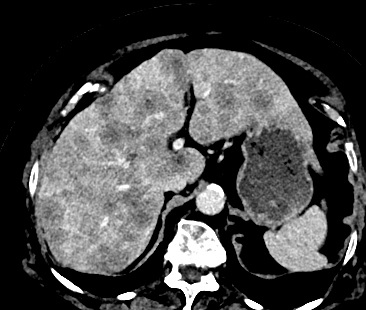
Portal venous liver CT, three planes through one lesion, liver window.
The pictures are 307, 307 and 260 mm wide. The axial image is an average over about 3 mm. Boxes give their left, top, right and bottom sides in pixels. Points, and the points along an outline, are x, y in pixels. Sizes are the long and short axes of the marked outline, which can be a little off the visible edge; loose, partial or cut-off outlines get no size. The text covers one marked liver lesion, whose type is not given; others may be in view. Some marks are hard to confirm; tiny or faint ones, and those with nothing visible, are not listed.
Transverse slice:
This slice shows a hypoattenuating mass in the left lobe. It measures about 70 HU against about 100 HU in the liver around it. It lies at (171, 64).
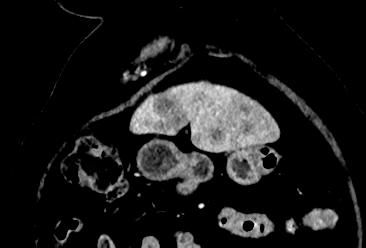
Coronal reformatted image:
33 x 29 mm. Its edge follows (162, 94) (167, 94) (172, 96) (176, 100) (177, 104) (181, 109) (185, 112) (187, 117) (187, 120) (183, 125) (177, 129) (168, 132) (160, 132) (154, 128) (154, 124) (159, 118) (154, 110) (153, 102) (157, 96).
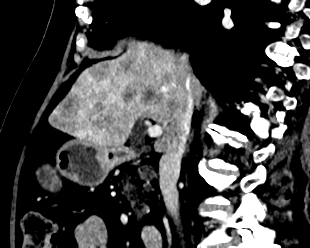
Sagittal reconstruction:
33 x 23 mm. Outline: (70, 94) (75, 95) (79, 102) (79, 110) (77, 114) (77, 129) (74, 132) (68, 132) (60, 129) (51, 122) (51, 117) (57, 109) (57, 107) (66, 96).
Impression: Hypoattenuating mass in the left lobe.